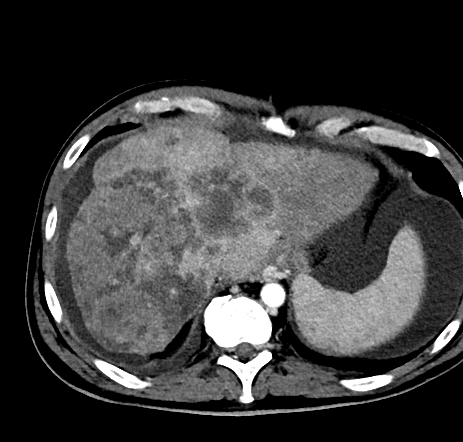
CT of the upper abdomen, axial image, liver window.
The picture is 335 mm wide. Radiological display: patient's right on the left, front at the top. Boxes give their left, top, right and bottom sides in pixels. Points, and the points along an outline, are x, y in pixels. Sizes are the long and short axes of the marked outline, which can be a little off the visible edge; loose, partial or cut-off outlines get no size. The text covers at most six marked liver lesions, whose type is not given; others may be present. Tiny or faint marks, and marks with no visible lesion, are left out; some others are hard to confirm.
- Findings: At least two marked liver lesions are seen on this slice. (1) Large hypoattenuating lesion in the liver, at (229, 202). (2) Hypoattenuating focal lesion, 8 mm, in the liver, outline (170, 136) (175, 137) (177, 140) (174, 144) (171, 145) (167, 144) (166, 142).
- Appearance: Lesion 1's attenuation is about 55 HU; the adjacent liver is about 75 HU. It may consist of adjoining lesions.
- Impression: Multiple liver lesions in both lobes.